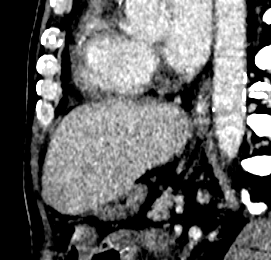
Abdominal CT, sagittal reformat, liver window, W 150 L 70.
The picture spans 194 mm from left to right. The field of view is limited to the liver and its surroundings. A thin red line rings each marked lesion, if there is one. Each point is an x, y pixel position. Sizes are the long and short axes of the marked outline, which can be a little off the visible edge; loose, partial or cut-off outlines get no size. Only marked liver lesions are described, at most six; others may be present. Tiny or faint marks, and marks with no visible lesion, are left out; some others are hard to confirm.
On this image: No liver lesion is outlined on this plane.